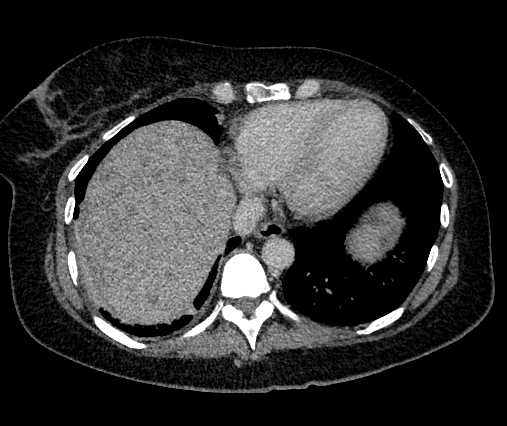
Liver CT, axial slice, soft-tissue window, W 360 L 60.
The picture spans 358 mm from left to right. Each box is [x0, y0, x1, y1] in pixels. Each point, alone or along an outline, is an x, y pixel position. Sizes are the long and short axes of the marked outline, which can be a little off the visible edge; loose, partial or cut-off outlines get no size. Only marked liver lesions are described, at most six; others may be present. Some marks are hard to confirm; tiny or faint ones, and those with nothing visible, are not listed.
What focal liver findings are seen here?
A hypoattenuating focal lesion is seen in the right liver lobe, posteriorly; it measures about 3 mm on this slice. It is too small to characterize.
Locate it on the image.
Its bounding box is [167, 273, 170, 276].